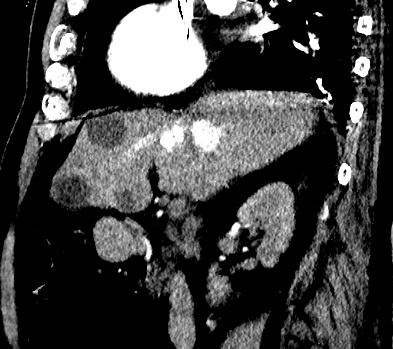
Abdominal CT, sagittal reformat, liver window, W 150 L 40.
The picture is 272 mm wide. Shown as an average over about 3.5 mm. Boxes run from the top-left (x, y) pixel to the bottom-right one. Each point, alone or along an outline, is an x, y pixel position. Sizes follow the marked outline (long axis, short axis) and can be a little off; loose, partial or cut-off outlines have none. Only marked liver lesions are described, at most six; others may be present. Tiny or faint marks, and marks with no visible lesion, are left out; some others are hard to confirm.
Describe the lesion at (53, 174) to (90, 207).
Round hypoattenuating lesion in the liver, about 29 x 26 mm. Its attenuation is about 0 HU; the adjacent liver is about 45 HU.
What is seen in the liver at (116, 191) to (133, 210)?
Ovoid hypoattenuating focal lesion in the liver, subcapsular, about 15 x 11 mm. Its attenuation is about 15 HU; the adjacent liver is about 45 HU.
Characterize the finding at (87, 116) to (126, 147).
Hypoattenuating lesion in the liver, subcapsular, about 29 x 23 mm. It measures about 10 HU against about 50 HU in the liver around it.